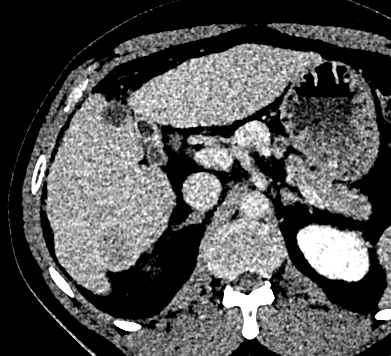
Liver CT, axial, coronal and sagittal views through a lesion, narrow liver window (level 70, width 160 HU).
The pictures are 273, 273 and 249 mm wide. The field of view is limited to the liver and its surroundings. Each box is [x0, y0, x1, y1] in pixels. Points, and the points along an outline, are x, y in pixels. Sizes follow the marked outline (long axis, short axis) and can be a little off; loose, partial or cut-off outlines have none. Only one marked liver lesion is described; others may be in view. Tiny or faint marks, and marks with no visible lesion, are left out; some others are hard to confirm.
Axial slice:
There is a rounded hypoattenuating lesion in the right liver lobe, toward the front, subcapsular, measuring about 19 x 18 mm. It measures about 35 HU against about 90 HU in the liver around it. Its margin is well defined. Position: [101, 102, 127, 126].
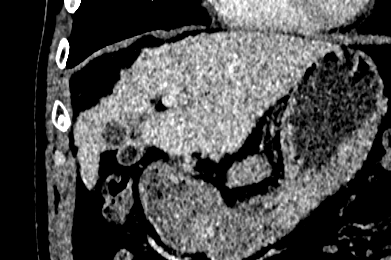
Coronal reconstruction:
19 x 18 mm. Location on the image: [101, 120, 127, 145].
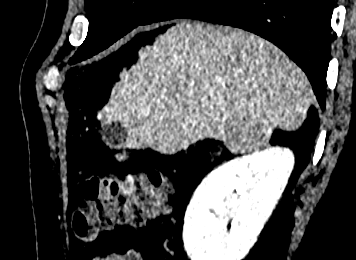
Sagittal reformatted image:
19 x 18 mm. Its bounding box is [102, 122, 126, 145].
Impression: The lesion has a longest axial diameter of 19 mm over all slices, spans 18 mm from top to bottom and holds about 3 mL.